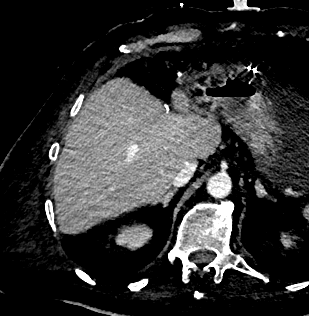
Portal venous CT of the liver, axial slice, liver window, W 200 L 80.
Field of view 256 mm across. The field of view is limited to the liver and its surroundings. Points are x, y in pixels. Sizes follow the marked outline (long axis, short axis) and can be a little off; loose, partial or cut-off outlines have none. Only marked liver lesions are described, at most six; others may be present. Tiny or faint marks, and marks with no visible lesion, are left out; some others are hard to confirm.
Description: No liver lesion is outlined on this slice.